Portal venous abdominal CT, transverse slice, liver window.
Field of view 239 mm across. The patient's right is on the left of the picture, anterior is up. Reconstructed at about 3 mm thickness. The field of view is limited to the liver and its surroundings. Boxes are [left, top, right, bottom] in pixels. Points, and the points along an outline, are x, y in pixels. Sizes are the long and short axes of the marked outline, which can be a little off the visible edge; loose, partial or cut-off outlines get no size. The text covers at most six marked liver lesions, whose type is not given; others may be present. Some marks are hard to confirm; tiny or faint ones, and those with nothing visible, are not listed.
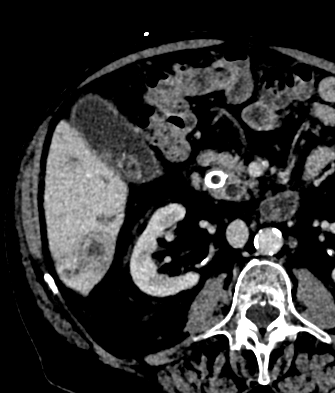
This slice shows a hypoattenuating mass in the right liver lobe, about 42 x 28 mm. It is hypoattenuating to the liver parenchyma by about 25 HU (75 versus 100 HU). It enhances only in part, measuring from about 35 to 95 HU. Its edge follows 90,232 101,232 106,235 109,240 109,250 105,269 102,272 86,270 77,274 65,276 63,274 63,269 67,260 67,255 81,237.